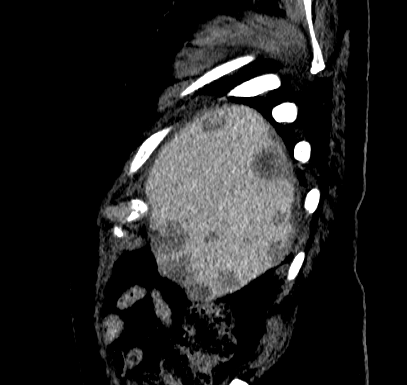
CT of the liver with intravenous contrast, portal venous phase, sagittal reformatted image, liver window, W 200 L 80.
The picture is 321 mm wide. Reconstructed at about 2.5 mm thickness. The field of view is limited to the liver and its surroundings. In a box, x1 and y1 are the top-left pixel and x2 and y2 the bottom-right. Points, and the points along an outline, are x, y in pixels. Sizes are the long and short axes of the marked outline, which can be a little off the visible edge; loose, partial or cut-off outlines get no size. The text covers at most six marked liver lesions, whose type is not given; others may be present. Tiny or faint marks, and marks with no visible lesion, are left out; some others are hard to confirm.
- Findings: Seven marked liver lesions are seen on this plane. (1) Large hypoattenuating, poorly enhancing lesion, in the right liver lobe, at (170, 240). (2) Hypoattenuating, poorly enhancing lesion, in the right hepatic lobe, toward the back, at (268, 164). Only its margin lies in this plane. (3) Hypoattenuating lesion, in the right liver lobe, toward the back, at (277, 250). (4) Hypoattenuating lesion in the right lobe, at (214, 122). Only its margin lies in this plane. (5) 1.7 x 1.4 cm hypoattenuating lesion in the right lobe, within x1=217 y1=270 x2=236 y2=287. (6) 1.0 x 0.6 cm hypoattenuating focal lesion in the right hepatic lobe, within x1=205 y1=232 x2=216 y2=240.
- Appearance: Lesion 1's attenuation is about 55 HU; the adjacent liver is about 90 HU. It may consist of adjoining lesions.
- Impression: Multiple liver lesions in the right lobe. All are hypoattenuating to the liver.